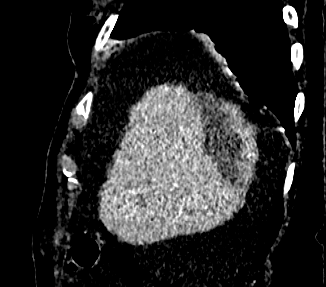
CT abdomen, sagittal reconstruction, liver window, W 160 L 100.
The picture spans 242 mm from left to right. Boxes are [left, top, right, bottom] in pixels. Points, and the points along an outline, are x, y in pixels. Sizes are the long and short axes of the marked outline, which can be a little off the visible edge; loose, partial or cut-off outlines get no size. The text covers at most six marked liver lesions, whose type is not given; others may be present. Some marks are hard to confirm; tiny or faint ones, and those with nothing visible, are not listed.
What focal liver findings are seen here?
There is a lobulated hypoattenuating lesion in the right hepatic lobe, measuring about 69 by 28 mm overall.
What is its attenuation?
It measures about 70 HU against about 115 HU in the liver around it. It could be a cluster of lesions or two adjacent lesions that have merged.
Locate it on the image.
Its edge follows 201,98 211,98 212,100 220,102 221,108 228,116 229,127 237,133 240,139 240,146 236,158 238,170 238,181 236,184 232,184 221,176 217,164 208,157 204,151 202,117 196,101.